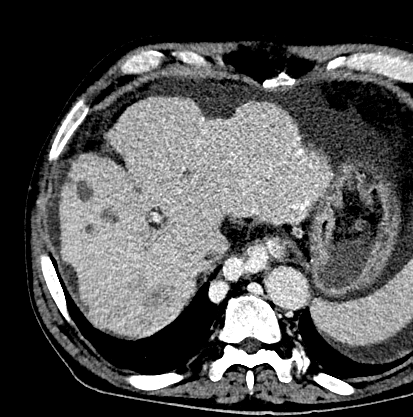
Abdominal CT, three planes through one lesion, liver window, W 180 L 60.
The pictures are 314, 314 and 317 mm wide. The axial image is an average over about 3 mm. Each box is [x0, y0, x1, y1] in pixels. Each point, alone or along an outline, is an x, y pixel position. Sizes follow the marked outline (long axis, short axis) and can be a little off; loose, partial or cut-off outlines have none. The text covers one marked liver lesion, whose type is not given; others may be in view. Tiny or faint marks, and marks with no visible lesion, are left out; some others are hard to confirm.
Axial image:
Hypoattenuating lesion in the right liver lobe, about 1.6 x 1.3 cm. Its attenuation is about 35 HU; the adjacent liver is about 90 HU. It is well defined. Its edge follows 79,181 84,181 91,187 93,193 90,198 82,200 78,197 76,192 76,185.
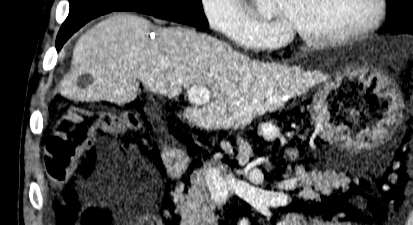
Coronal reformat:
1.4 x 1.2 cm. Its outline runs through 83,72 87,72 88,74 90,74 93,79 92,83 86,88 81,88 77,86 76,83 77,76 82,74.
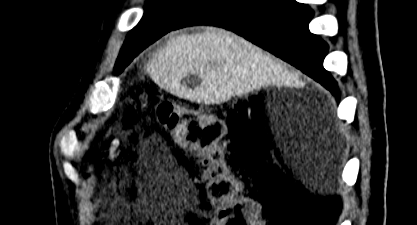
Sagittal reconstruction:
1.5 x 1.3 cm. Outline: 189,72 191,72 192,74 197,74 200,79 200,83 194,88 188,88 181,83 181,79.
Impression: The lesion has a longest axial diameter of 16 mm over all slices, spans 13 mm from top to bottom and holds about 1.3 mL.